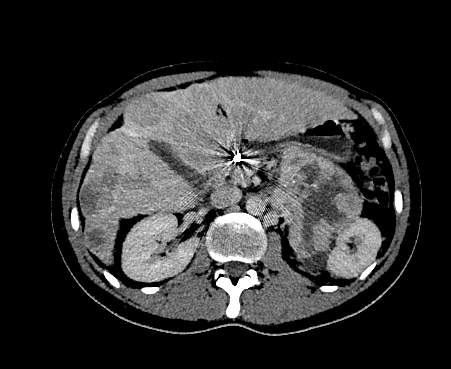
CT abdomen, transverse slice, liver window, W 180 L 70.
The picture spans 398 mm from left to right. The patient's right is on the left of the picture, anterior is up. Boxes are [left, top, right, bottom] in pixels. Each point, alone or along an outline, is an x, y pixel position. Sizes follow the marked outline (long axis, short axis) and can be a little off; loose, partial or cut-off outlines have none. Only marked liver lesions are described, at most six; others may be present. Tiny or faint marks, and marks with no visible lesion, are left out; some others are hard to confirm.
This slice shows at least two marked liver lesions. (1) Hypoattenuating lesion, 4.4 x 2.9 cm, in the right hepatic lobe, within [80, 171, 119, 213]. (2) Round hypoattenuating lesion, 2.2 x 2.0 cm, in the right hepatic lobe, posteriorly, within [86, 228, 108, 251]. Lesion 1 is hypoattenuating to the liver parenchyma by about 20 HU (60 versus 80 HU).